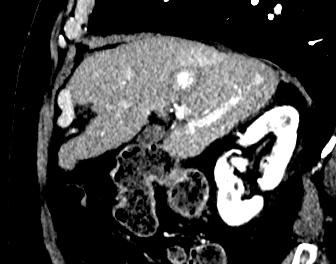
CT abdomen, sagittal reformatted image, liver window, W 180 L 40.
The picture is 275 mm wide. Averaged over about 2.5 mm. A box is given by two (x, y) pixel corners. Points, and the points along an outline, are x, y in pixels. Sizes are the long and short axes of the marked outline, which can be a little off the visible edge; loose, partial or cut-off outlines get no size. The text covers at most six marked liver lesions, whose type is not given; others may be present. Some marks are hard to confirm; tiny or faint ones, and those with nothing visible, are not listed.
On this image: A hyperattenuating focal lesion is seen in the right lobe. Its attenuation is about 85 HU; the adjacent liver is about 65 HU. Its attenuation is heterogeneous. Position: (185, 80).
Summary: Hyperattenuating focal lesion in the right lobe on this plane.